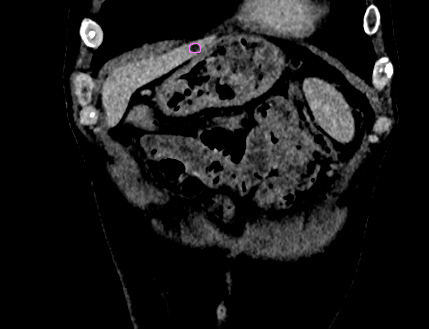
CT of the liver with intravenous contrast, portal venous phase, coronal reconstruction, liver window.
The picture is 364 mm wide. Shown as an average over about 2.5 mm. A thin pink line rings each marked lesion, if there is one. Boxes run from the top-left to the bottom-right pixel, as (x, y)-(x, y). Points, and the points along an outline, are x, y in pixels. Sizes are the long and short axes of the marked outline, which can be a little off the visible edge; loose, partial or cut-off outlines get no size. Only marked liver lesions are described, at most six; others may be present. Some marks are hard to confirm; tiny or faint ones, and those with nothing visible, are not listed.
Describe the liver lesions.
There is a hypoattenuating lesion in the left lobe, measuring about 0.9 x 0.7 cm. At this size it is too small to characterize.